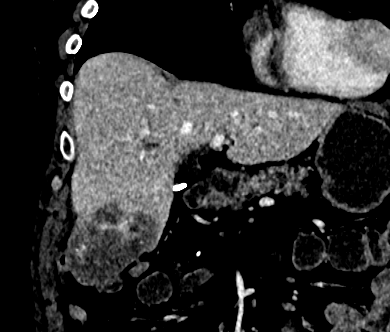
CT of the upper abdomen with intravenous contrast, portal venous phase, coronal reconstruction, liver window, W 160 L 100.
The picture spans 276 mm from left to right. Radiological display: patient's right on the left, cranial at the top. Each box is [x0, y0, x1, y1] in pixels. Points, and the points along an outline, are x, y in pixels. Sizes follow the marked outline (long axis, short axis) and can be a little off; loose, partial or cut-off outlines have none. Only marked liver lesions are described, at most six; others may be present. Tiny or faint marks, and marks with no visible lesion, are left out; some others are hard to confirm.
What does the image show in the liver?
There is a hypoattenuating mass mainly in the right lobe, subcapsular, measuring about 7.1 x 4.8 cm.
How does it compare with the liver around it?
Its attenuation is about 60 HU; the adjacent liver is about 105 HU. It shows heterogeneous contrast enhancement, from about 40 to 100 HU.
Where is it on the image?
Location on the image: [66, 204, 158, 286].